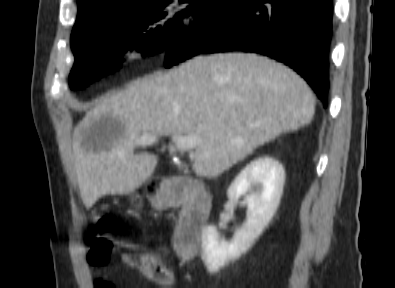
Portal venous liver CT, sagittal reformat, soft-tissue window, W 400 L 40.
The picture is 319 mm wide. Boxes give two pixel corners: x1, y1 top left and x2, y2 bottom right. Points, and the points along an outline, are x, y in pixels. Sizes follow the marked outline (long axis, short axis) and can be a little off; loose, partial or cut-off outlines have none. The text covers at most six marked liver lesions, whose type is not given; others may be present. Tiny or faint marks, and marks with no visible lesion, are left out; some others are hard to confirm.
- Findings: A hypoattenuating focal lesion is seen in the liver; it measures about 4.1 x 3.0 cm on this plane.
- Appearance: It measures about 20 HU against about 85 HU in the liver around it.
- Position: Its outline runs through 106,111 109,111 114,117 120,117 120,120 123,121 126,127 124,138 115,144 111,150 96,150 95,154 94,150 82,150 80,147 80,130 87,127 93,117 105,114.
- Impression: Hypoattenuating focal lesion in the liver, 4.1 cm on this plane.